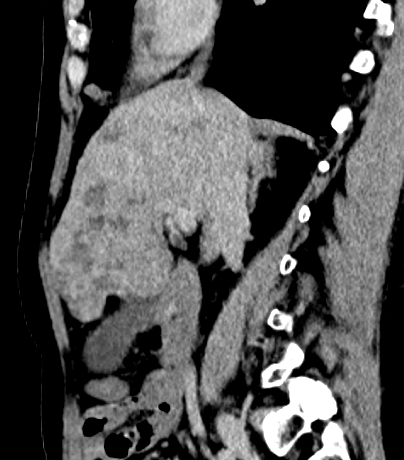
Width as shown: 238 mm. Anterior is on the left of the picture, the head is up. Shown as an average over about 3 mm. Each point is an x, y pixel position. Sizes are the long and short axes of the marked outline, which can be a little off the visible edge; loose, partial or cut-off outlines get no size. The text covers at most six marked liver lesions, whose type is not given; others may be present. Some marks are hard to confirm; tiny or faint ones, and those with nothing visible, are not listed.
CT of the upper abdomen, sagittal reformat, liver window.
- Findings: This plane shows three marked liver lesions. (1) Large lobulated heterogeneous mass in the liver, at (103, 243). (2) Hypoattenuating lesion, 1.2 x 1.0 cm, in the left liver lobe, at (109, 134). (3) 0.7 cm hypoattenuating lesion in the liver, at (200, 125). Lesion 3 is too small to characterize.
- Appearance: Lesion 1 could be a cluster of lesions or two adjacent lesions that have merged.
- Impression: Three liver lesions on this plane.